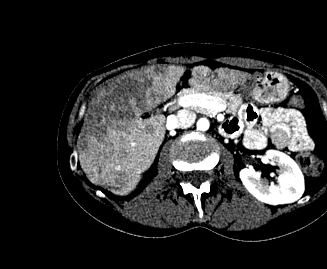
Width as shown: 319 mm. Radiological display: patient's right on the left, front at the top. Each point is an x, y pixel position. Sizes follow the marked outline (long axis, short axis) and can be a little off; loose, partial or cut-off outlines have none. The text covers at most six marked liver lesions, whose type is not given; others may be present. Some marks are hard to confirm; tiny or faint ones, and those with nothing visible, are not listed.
CT of the upper abdomen, axial image, liver window.
Description: This slice shows at least three marked liver lesions. (1) Large hypoattenuating mass lesion mostly in the right hepatic lobe, at (119, 104). (2) Hypoattenuating lesion in the liver, subcapsular, at (158, 68). (3) 9 mm hypoattenuating focal lesion in the right hepatic lobe, at (149, 128). Lesion 1 is hypoattenuating to the liver parenchyma by about 35 HU (70 versus 105 HU). It could be a cluster of lesions or two adjacent lesions that have merged.
Impression: Multiple liver lesions. All are hypoattenuating to the liver.